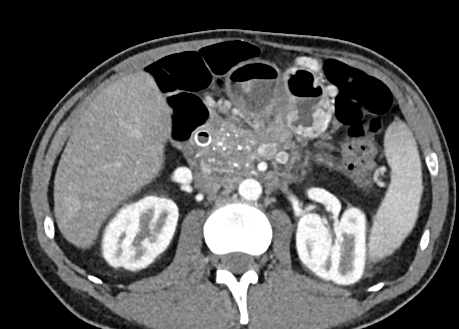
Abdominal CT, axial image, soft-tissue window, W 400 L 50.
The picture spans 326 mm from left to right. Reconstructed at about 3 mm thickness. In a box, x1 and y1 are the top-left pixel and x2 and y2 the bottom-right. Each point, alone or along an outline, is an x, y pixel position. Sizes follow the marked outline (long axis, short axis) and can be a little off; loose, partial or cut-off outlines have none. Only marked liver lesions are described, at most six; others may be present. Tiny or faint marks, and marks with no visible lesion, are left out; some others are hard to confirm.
Findings: This slice shows a rounded hyperattenuating lesion in the right lobe, about 12 x 11 mm. It is hyperattenuating to the liver parenchyma by about 30 HU (115 versus 85 HU). Its bounding box is x1=66 y1=198 x2=80 y2=211.
IMPRESSION: Rounded hyperattenuating lesion in the right lobe, 1.2 cm on this slice.